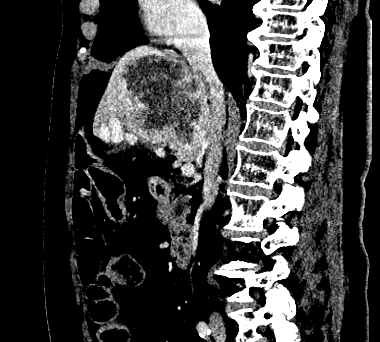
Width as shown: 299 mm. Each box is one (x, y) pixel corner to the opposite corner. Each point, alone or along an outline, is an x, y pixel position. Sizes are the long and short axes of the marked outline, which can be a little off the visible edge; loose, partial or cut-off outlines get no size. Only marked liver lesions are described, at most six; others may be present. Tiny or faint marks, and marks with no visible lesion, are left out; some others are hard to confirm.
CT of the liver, portal venous phase, sagittal reformat, liver window.
Findings: A large lobulated hypoattenuating lesion is seen mainly in the left lobe. Its attenuation is about 55 HU; the adjacent liver is about 115 HU. It enhances only in part, measuring from about 25 to 125 HU. It may consist of adjoining lesions. It lies at (164, 86).
IMPRESSION: Large lobulated hypoattenuating lesion mainly in the left lobe.